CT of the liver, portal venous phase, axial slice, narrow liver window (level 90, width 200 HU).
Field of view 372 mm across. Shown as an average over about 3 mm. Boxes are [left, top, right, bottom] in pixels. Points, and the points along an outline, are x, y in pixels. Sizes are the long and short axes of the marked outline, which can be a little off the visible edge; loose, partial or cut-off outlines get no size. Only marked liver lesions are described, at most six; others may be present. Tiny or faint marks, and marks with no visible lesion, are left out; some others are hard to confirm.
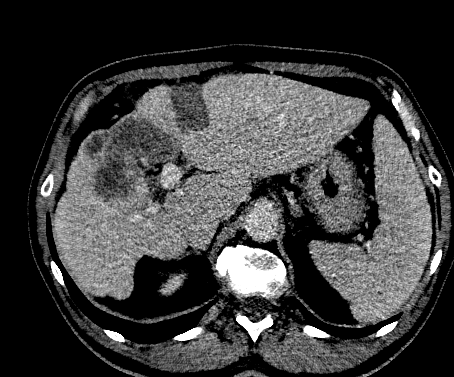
This slice shows two marked areas that join into one lesion outside it. (1a) Lobulated hypoattenuating, poorly enhancing part, 78 x 59 mm overall, mostly in the right hepatic lobe, within [83, 117, 177, 200]. (1b) 37 x 27 mm oval poorly enhancing, hypoattenuating part in the liver, within [172, 87, 206, 130]. Part 1a is hypoattenuating to the liver parenchyma by about 50 HU (50 versus 100 HU). It may consist of adjoining lesions.